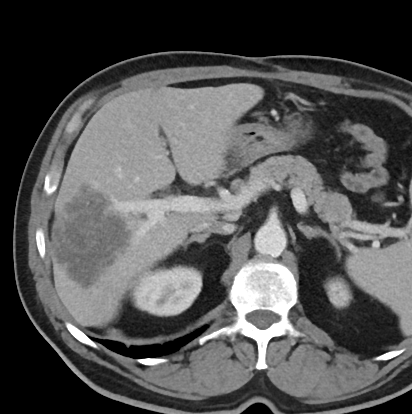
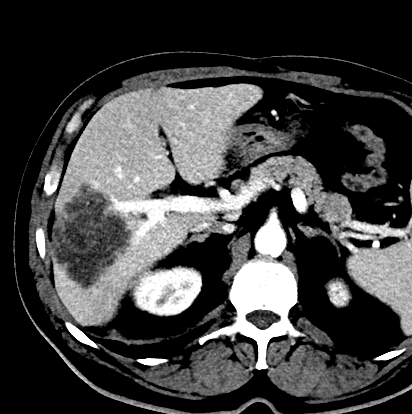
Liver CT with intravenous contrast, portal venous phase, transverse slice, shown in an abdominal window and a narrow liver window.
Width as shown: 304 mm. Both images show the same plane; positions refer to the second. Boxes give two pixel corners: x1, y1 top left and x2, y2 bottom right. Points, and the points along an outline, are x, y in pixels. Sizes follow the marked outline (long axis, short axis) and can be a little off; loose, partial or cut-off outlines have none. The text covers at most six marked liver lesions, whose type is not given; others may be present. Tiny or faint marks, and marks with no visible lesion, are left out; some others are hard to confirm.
A poorly enhancing, hypoattenuating mass is seen in the right hepatic lobe; it measures about 76 x 58 mm on this slice. It measures about 35 HU against about 100 HU in the liver around it. Location on the image: x1=51 y1=185 x2=130 y2=287.